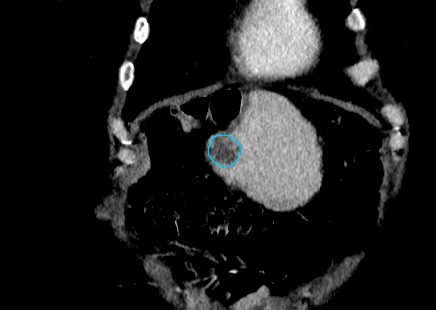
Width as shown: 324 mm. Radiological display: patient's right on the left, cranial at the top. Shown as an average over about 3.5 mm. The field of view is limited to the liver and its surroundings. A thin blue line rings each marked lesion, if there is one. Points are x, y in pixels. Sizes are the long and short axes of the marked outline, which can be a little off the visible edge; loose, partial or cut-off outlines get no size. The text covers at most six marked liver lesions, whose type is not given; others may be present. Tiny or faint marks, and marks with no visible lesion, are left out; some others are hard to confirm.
CT of the liver, portal venous phase, coronal reformatted image, liver window.
{"findings": "There is a poorly enhancing, hypoattenuating focal lesion in the left hepatic lobe, measuring about 24 by 22 mm.", "appearance": "Its attenuation is about 50 HU; the adjacent liver is about 105 HU.", "impression": "Poorly enhancing, hypoattenuating focal lesion in the left hepatic lobe, up to 2.4 cm here."}